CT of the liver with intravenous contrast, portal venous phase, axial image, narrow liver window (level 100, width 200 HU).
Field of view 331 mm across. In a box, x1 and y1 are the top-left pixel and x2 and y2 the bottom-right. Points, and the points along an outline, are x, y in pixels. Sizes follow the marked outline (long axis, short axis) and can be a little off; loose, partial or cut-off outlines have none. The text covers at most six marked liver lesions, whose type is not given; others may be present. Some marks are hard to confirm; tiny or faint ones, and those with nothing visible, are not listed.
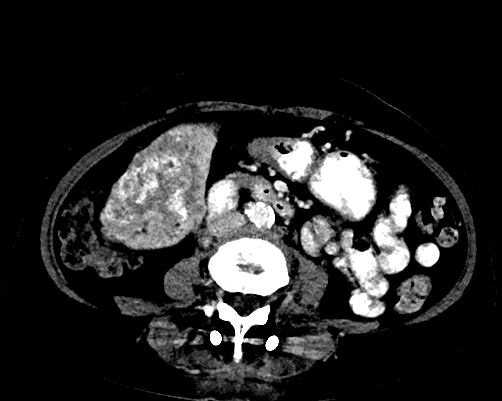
There is an ovoid mass lesion mainly in the right lobe, abutting the liver capsule, measuring about 75 by 56 mm. It enhances unevenly, from about 80 to 170 HU. Position: x1=110 y1=134 x2=202 y2=243.